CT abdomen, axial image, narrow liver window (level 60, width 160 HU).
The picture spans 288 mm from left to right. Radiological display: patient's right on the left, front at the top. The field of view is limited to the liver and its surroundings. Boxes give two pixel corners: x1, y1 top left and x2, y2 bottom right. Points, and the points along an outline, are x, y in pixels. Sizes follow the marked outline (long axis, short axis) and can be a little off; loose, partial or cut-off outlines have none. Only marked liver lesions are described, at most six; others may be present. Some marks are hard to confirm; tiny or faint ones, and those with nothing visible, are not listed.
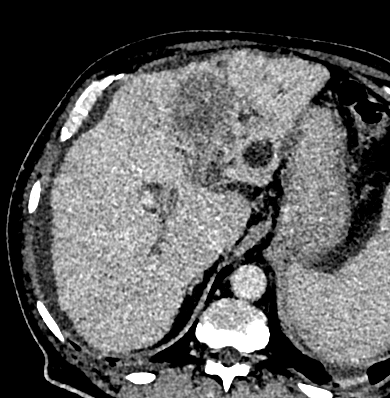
Findings: This slice shows at least two marked liver lesions. (1) Large hypoattenuating lesion, in the left liver lobe, at (205, 109). (2) Round hypoattenuating lesion, 24 by 21 mm, in the left hepatic lobe, outline 264,140 268,140 272,144 273,152 271,160 265,166 253,167 244,160 243,153 250,143. Lesion 1 is hypoattenuating to the liver parenchyma by about 25 HU (55 versus 80 HU).
Summary: Multiple liver lesions in the left lobe.